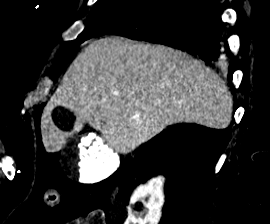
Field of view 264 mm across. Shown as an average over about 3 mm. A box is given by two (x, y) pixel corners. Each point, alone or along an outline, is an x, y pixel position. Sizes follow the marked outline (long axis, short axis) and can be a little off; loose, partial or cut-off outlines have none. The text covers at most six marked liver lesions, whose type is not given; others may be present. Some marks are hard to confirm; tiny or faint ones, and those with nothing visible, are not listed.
CT of the upper abdomen, sagittal reformatted image, narrow liver window (level 100, width 160 HU).
There is a hypoattenuating focal lesion in the right liver lobe, toward the front, measuring about 28 x 21 mm. Its margin is well defined. Its outline runs through (56, 106) (63, 106) (64, 108) (68, 109) (73, 113) (75, 118) (73, 126) (70, 130) (63, 130) (59, 128) (54, 123) (52, 118) (52, 111).